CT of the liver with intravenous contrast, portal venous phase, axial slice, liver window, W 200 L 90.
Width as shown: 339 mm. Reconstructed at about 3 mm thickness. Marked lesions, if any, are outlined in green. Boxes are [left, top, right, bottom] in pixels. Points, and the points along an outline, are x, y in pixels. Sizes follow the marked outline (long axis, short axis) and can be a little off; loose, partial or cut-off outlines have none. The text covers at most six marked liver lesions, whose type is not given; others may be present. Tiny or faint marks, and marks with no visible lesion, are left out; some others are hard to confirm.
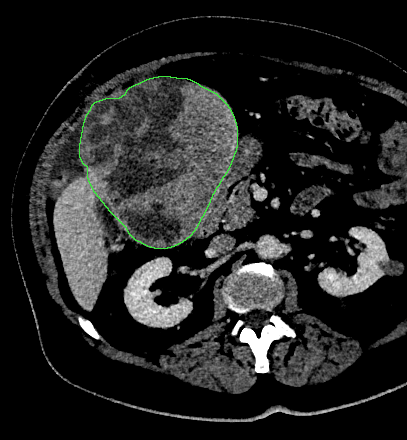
Description: Hypoattenuating mass lesion in the liver, subcapsular, about 143 by 128 mm. It measures about 50 HU against about 105 HU in the liver around it. It is partially enhancing, ranging from about 15 to 85 HU.
Impression: Hypoattenuating mass lesion, 14.3 cm, in the liver.